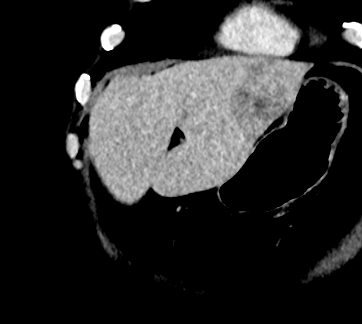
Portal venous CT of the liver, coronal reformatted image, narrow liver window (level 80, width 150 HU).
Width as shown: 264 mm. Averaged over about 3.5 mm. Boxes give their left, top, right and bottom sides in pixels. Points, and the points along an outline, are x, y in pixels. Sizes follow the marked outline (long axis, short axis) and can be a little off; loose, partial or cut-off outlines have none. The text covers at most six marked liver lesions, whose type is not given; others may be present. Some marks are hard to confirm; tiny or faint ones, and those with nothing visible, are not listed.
- Findings: A faintly hypoattenuating mass lesion is seen in the left liver lobe.
- Appearance: It is hypoattenuating to the liver parenchyma by about 15 HU (85 versus 100 HU).
- Position: (252, 99).
- Impression: Faintly hypoattenuating mass lesion in the left liver lobe on this plane.